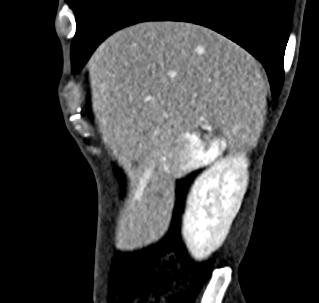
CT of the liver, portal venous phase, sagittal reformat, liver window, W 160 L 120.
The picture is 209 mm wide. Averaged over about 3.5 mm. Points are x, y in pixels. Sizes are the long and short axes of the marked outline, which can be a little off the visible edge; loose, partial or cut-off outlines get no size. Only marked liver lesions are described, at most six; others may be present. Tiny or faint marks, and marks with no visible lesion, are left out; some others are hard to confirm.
{"findings": "This plane shows a hyperattenuating mass lesion in the right hepatic lobe.", "appearance": "It measures about 170 HU against about 130 HU in the liver around it. It shows heterogeneous contrast enhancement.", "position": "(200, 147).", "impression": "Hyperattenuating mass lesion in the right hepatic lobe on this plane."}